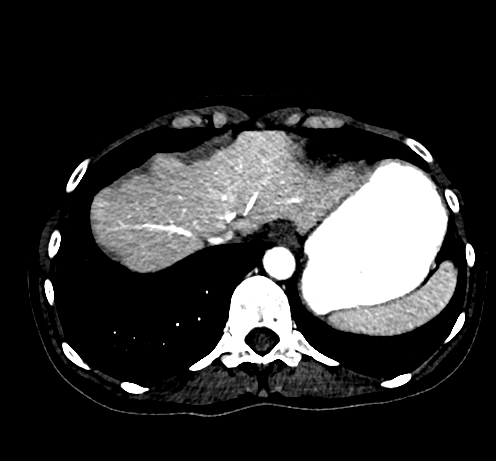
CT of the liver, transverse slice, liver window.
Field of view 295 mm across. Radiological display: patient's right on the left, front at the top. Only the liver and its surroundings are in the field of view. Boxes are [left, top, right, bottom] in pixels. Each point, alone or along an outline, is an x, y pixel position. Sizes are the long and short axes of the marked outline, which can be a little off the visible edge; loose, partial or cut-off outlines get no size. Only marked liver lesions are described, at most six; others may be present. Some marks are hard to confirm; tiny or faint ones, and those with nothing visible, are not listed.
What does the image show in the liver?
No liver lesion is outlined on this slice. Liver attenuation is about 150 HU.